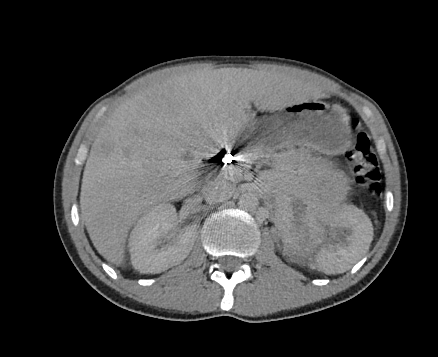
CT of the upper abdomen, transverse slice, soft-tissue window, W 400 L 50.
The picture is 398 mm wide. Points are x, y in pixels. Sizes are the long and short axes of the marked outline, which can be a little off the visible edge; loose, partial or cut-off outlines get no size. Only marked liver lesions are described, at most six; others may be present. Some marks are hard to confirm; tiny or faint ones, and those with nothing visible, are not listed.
Hypoattenuating focal lesion in the right liver lobe, about 15 by 12 mm. It is hypoattenuating to the liver parenchyma by about 20 HU (65 versus 85 HU).